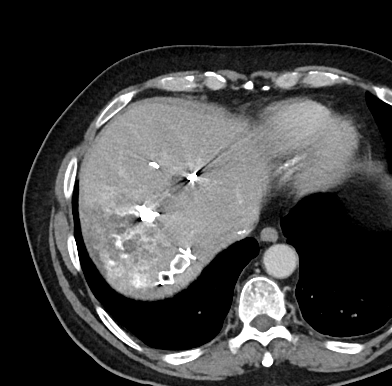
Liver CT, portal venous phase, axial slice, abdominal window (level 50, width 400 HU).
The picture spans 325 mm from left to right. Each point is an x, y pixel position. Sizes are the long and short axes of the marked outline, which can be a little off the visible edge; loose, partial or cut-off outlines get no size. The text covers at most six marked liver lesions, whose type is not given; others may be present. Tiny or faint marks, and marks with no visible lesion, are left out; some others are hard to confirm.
- Findings: Two marked liver lesions are seen on this slice. (1) Large heterogeneous mass, in the right liver lobe, subcapsular, at (124, 244). (2) Hypoattenuating lesion in the liver, at (177, 187).
- Appearance: Lesion 1 contains markedly hyperattenuating material (over 1000 HU).
- Impression: Two liver lesions on this slice.